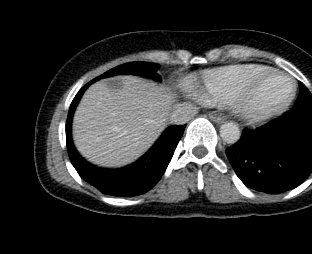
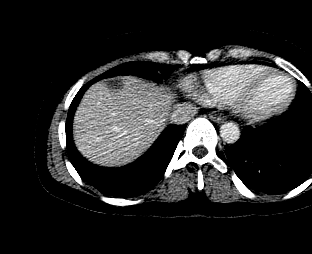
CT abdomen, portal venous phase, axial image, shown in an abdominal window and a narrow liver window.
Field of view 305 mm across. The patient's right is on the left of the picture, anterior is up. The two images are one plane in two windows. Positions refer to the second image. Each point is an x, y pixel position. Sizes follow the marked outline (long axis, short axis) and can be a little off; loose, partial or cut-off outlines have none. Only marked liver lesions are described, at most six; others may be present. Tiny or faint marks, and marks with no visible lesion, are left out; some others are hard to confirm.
- Findings: A poorly enhancing, hypoattenuating lesion is seen in the right hepatic lobe, anteriorly, subcapsular; it measures about 18 by 13 mm on this slice.
- Appearance: It is hypoattenuating to the liver parenchyma by about 55 HU (35 versus 90 HU).
- Impression: Poorly enhancing, hypoattenuating lesion in the right hepatic lobe, 1.8 cm on this slice.